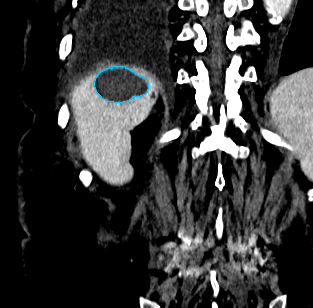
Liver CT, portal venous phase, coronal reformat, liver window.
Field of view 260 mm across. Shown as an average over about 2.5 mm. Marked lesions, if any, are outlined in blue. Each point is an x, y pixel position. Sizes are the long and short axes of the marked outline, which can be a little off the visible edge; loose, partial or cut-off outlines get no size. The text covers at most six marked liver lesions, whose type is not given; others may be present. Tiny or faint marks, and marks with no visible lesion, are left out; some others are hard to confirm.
FINDINGS: Hypoattenuating mass lesion in the right hepatic lobe, about 4.4 x 2.9 cm. It is hypoattenuating to the liver parenchyma by about 70 HU (30 versus 100 HU). It is well defined.
IMPRESSION: Hypoattenuating mass lesion in the right hepatic lobe, up to 4.4 cm here.